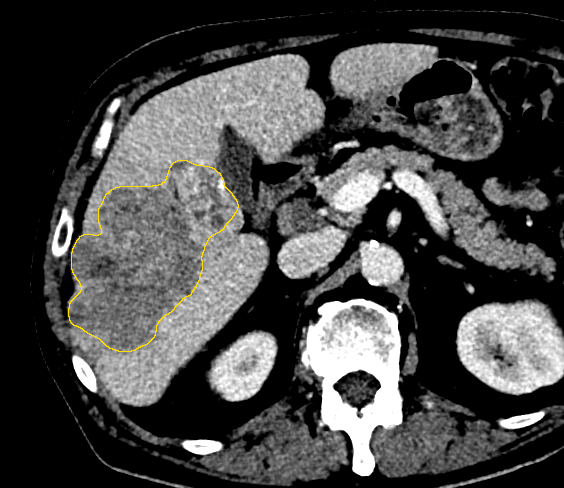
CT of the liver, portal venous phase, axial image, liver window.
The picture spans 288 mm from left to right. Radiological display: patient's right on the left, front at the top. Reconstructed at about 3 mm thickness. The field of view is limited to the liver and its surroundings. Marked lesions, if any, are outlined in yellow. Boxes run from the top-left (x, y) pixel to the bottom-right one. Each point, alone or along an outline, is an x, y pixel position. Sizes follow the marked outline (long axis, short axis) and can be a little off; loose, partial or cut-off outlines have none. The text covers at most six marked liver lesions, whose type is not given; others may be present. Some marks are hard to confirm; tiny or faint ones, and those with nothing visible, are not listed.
There is a hypoattenuating mass lesion in the right liver lobe, measuring about 107 by 64 mm. It is hypoattenuating to the liver parenchyma by about 25 HU (75 versus 100 HU).